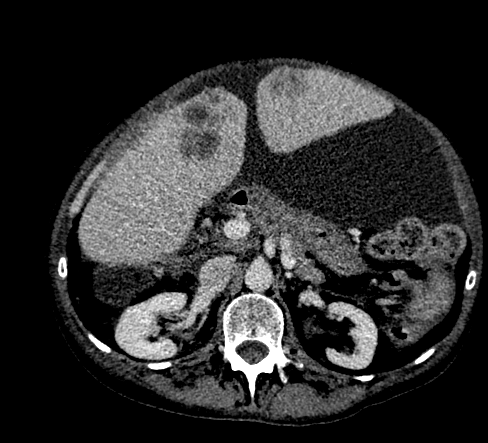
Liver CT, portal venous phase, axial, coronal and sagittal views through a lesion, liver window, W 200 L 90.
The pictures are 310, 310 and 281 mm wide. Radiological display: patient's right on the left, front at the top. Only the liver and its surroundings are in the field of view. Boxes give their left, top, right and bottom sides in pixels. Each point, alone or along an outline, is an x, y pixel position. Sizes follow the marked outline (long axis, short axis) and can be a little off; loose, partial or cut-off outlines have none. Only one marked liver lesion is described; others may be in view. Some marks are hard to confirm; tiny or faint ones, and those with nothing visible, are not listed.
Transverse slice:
Ovoid hypoattenuating lesion in the left hepatic lobe, about 26 x 17 mm. It is hypoattenuating to the liver parenchyma by about 25 HU (80 versus 105 HU). It lies within left=267, top=70, right=307, bottom=98.
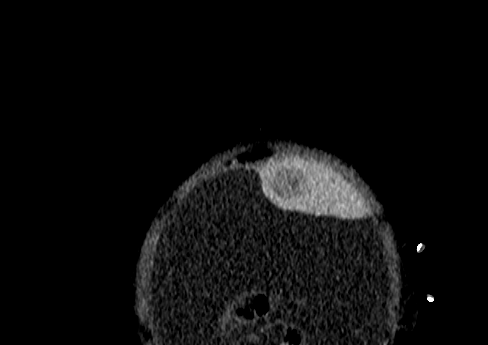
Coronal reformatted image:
25 x 22 mm. Position: left=268, top=167, right=305, bottom=201.
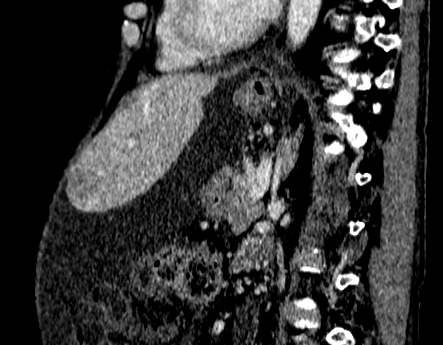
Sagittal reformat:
23 x 19 mm. Position: left=69, top=167, right=98, bottom=201.
Impression: The lesion is 2.6 x 1.9 x 2.2 cm in extent (transverse x anteroposterior x craniocaudal), about 5.2 mL.